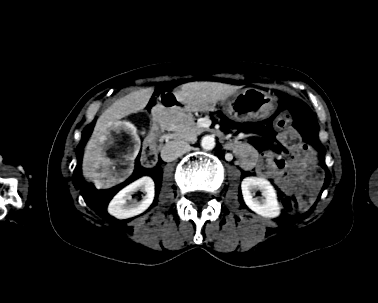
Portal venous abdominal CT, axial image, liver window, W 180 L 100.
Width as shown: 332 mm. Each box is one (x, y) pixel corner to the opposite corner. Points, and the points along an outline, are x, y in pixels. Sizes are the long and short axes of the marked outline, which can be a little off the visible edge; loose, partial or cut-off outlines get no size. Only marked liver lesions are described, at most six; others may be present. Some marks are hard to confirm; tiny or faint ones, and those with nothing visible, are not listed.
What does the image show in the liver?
A hypoattenuating mass lesion is seen in the right lobe; it measures about 49 x 38 mm on this slice.
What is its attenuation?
It is hypoattenuating to the liver parenchyma by about 40 HU (70 versus 110 HU). It enhances only in part, measuring from about 25 to 115 HU.
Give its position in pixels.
Location on the image: (97, 124) to (138, 178).